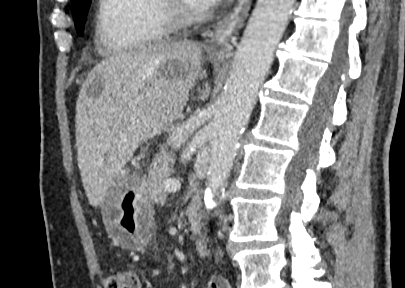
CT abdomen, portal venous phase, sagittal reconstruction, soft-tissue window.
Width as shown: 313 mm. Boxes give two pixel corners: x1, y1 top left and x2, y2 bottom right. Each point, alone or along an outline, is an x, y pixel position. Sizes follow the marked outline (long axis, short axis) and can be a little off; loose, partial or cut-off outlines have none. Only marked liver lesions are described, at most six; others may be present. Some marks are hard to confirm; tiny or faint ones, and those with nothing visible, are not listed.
Findings: Two marked liver lesions are seen on this plane. (1) Oval poorly enhancing, hypoattenuating focal lesion, 28 x 18 mm, in the left lobe, within x1=157 y1=58 x2=192 y2=80. (2) 21 x 15 mm oval poorly enhancing, hypoattenuating lesion in the left liver lobe, within x1=84 y1=72 x2=104 y2=97. Lesion 1 is hypoattenuating to the liver parenchyma by about 45 HU (45 versus 90 HU).
Impression: Multiple liver lesions in the left lobe, up to 2.8 cm here.